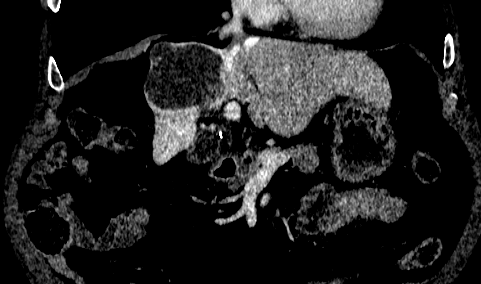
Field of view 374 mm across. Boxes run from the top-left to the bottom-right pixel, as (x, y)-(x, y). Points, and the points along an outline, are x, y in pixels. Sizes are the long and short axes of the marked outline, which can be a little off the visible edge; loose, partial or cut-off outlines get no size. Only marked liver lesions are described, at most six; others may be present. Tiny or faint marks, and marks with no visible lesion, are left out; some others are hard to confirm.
Portal venous liver CT, coronal reformatted image, liver window, W 200 L 120.
There is a poorly enhancing, hypoattenuating lesion in the liver, subcapsular, measuring about 67 by 60 mm. Its attenuation is about 40 HU; the adjacent liver is about 120 HU. Its outline runs through (163, 42) (165, 44) (173, 45) (205, 46) (219, 55) (221, 59) (220, 66) (224, 67) (224, 72) (220, 73) (222, 81) (220, 101) (212, 101) (203, 106) (189, 106) (183, 108) (162, 108) (150, 101) (145, 84) (147, 76) (153, 66) (151, 53) (154, 46) (162, 44).